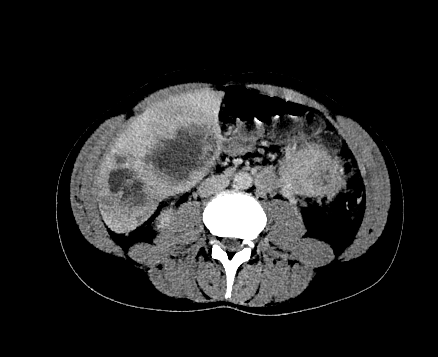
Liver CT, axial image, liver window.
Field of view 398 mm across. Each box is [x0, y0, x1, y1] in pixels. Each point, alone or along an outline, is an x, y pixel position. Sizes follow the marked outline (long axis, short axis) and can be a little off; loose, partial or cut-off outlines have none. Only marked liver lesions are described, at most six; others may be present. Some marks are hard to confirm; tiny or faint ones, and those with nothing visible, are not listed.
Two focal liver lesions are marked on this slice. (1) Large hypoattenuating lesion, in the liver, at (175, 158). (2) 51 x 30 mm hypoattenuating lesion in the right lobe, within [107, 155, 148, 207]. Lesion 1 is hypoattenuating to the liver parenchyma by about 40 HU (35 versus 75 HU).